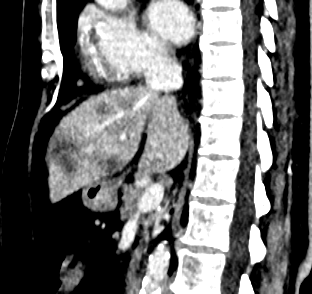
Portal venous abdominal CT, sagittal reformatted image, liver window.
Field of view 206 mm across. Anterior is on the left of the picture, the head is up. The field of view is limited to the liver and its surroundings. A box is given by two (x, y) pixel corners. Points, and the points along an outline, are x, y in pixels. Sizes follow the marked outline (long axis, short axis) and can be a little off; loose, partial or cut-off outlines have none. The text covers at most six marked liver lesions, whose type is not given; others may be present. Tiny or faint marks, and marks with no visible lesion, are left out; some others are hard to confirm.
{"findings": "There are at least three marked areas on this plane; they are parts of at least two liver lesions. (1) 3.0 x 2.2 cm poorly enhancing, hypoattenuating lesion in the left liver lobe, abutting the liver capsule, outline (57, 132) (70, 136) (79, 148) (75, 170) (70, 175) (65, 173) (60, 167) (50, 163) (48, 160) (48, 147) (52, 136). (2a) Poorly enhancing, hypoattenuating part, in the liver, at (109, 163). (2b) Hypoattenuating part, 0.9 cm, in the liver, outline (102, 103) (107, 106) (109, 111) (105, 116) (101, 116) (96, 111) (97, 106).", "appearance": "Lesion 1's attenuation is about 50 HU; the adjacent liver is about 100 HU.", "impression": "Multiple liver lesions. All are hypoattenuating to the liver."}